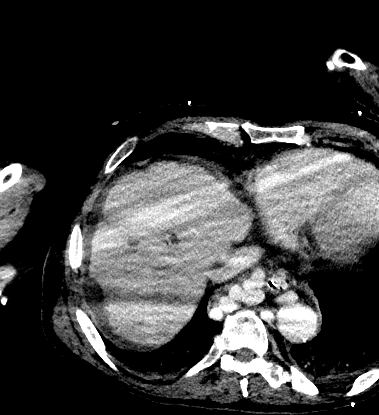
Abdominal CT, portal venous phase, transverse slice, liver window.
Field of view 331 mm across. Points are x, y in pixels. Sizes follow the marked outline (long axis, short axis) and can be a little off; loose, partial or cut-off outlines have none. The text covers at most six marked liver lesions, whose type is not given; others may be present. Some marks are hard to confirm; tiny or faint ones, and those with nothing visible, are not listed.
There is a hypoattenuating lesion in the liver. It measures about 80 HU against about 125 HU in the liver around it. It lies at (133, 242).